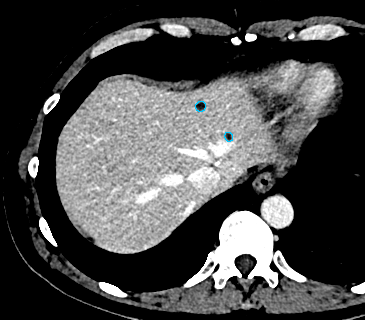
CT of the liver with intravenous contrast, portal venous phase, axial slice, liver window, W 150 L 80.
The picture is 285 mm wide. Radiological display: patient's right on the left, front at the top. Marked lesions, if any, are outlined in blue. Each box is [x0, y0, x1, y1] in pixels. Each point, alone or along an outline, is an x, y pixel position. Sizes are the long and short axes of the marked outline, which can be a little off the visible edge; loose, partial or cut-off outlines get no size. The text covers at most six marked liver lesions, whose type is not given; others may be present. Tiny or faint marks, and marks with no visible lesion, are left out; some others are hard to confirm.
Two marked liver lesions are seen on this slice. (1) Hypoattenuating focal lesion, 7 mm, in the liver, at (200, 106). (2) Hypoattenuating lesion, 6 mm, in the liver, at (228, 136). Lesion 2 is too small to characterize.